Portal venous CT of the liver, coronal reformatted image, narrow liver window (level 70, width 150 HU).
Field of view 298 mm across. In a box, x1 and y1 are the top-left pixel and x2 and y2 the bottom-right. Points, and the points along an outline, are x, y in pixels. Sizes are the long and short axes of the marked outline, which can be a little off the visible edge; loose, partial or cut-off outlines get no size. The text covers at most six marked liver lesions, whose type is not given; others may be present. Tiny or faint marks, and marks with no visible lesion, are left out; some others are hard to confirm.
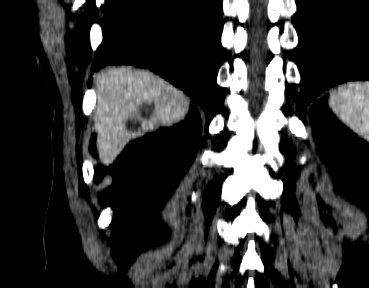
- Findings: Poorly enhancing, hypoattenuating mass in the right hepatic lobe, about 3.1 x 1.6 cm overall.
- Appearance: Its attenuation is about 35 HU; the adjacent liver is about 80 HU. It could be a cluster of lesions or two adjacent lesions that have merged.
- Position: 141,102 153,102 154,113 153,116 149,117 149,120 144,121 140,132 131,132 131,130 126,129 125,126 127,117 132,117 133,114 137,113 138,105 140,105.
- Impression: Poorly enhancing, hypoattenuating mass in the right hepatic lobe, up to 3.1 cm here.